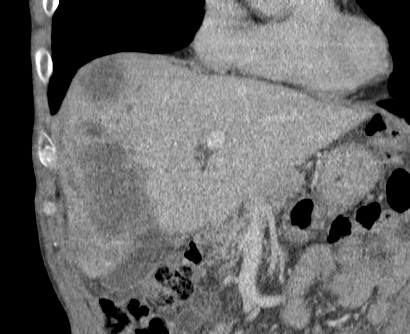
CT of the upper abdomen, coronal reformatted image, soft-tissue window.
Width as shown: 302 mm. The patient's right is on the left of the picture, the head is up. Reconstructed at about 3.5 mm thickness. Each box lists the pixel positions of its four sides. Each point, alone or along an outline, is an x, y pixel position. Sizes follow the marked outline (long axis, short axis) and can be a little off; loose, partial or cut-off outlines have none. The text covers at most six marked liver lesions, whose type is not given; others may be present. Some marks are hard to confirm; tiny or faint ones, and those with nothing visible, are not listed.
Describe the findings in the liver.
One marked liver lesion appears as two separate parts on this plane. (1a) Large hypoattenuating part, in the right hepatic lobe, at (112, 188). (1b) 39 x 34 mm round hypoattenuating part in the right liver lobe, subcapsular, within left=77, top=57, right=127, bottom=106.
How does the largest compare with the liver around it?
Part 1a is hypoattenuating to the liver parenchyma by about 40 HU (40 versus 80 HU). It could be a cluster of lesions or two adjacent lesions that have merged.